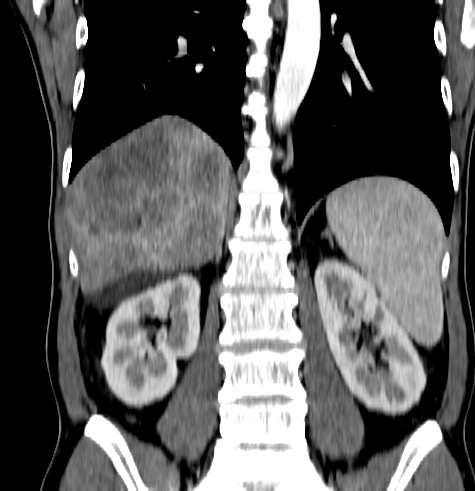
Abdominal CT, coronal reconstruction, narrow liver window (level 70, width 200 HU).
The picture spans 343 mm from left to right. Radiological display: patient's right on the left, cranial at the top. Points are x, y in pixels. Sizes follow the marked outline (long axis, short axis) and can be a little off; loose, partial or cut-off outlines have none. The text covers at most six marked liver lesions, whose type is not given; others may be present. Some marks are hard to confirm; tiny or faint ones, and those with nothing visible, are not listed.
There are four marked areas on this plane; they are parts of two liver lesions. (1a) Large hypoattenuating part in the right hepatic lobe, subcapsular, at (137, 184). (1b) Mildly hypoattenuating part, mostly in the right hepatic lobe, at (199, 237). (1c) 37 x 25 mm ovoid hypoattenuating part in the liver, at (204, 178). (2) Mildly hypoattenuating lesion in the right lobe, at (124, 257). Part 1a's attenuation is about 50 HU; the adjacent liver is about 75 HU.